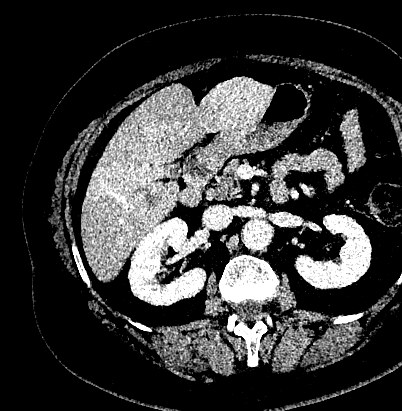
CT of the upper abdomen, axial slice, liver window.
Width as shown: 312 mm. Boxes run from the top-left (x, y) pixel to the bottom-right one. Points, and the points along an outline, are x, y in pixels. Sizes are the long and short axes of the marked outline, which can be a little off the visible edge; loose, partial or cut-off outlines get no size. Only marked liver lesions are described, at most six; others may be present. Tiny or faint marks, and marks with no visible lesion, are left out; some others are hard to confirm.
FINDINGS: This slice shows a hypoattenuating lesion in the right liver lobe. Position: (153, 195).
Summary: Hypoattenuating lesion in the right liver lobe.